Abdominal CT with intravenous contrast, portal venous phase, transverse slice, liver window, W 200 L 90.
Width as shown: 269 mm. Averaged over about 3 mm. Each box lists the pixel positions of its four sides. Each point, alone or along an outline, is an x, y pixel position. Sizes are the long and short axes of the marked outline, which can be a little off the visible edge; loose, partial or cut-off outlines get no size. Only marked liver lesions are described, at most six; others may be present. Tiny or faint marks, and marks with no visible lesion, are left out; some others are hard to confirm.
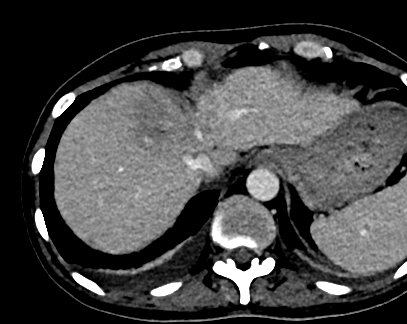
FINDINGS: Mildly hypoattenuating lesion in the liver. It is larger on the slices below. Its attenuation is about 80 HU; the adjacent liver is about 95 HU. It lies at (154, 125).
Impression: Mildly hypoattenuating lesion in the liver.